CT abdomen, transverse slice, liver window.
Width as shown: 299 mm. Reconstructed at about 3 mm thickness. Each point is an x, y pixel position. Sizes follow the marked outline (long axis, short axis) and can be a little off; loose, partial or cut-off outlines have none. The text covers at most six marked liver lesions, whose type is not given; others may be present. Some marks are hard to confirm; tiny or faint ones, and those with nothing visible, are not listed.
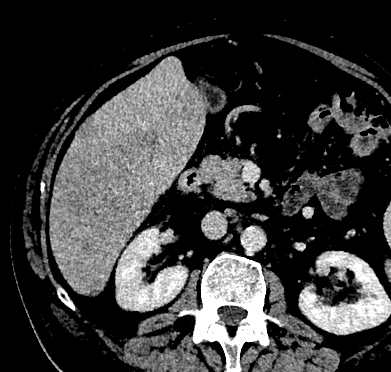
Findings: This slice shows a mildly hypoattenuating lesion in the liver. It is hypoattenuating to the liver parenchyma by about 15 HU (50 versus 65 HU). Location on the image: (150, 140).
Conclusion: Mildly hypoattenuating lesion in the liver on this slice.